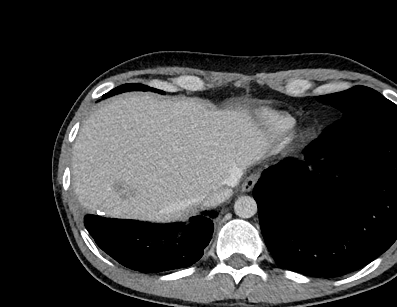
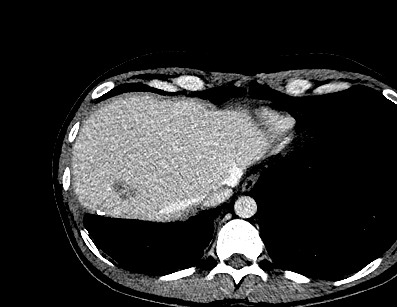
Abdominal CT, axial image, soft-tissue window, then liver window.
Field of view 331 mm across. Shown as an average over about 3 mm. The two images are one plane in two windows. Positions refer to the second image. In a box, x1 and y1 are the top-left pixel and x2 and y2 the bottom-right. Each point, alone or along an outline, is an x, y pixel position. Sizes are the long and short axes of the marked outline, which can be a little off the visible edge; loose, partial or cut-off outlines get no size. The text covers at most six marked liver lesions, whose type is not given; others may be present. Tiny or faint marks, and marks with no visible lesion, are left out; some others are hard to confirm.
{"findings": "Oval hypoattenuating focal lesion in the right liver lobe, toward the back. This slice passes near its upper end.", "appearance": "Its attenuation is about 65 HU; the adjacent liver is about 95 HU.", "position": "(124, 191).", "impression": "Oval hypoattenuating focal lesion in the right liver lobe on this slice."}